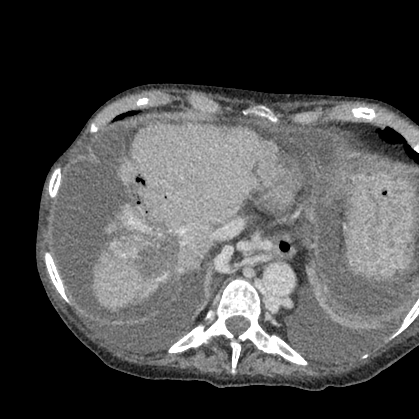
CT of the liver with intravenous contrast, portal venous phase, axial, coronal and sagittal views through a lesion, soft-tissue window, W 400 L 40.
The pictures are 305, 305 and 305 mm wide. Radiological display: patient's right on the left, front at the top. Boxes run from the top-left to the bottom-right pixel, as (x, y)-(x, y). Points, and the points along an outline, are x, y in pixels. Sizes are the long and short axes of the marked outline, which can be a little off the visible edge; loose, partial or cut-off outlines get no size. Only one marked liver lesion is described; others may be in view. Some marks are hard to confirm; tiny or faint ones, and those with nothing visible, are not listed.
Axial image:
This slice shows a hypoattenuating mass in the right hepatic lobe. It measures about 55 HU against about 95 HU in the liver around it. It enhances only in part, measuring from about 30 to 110 HU. It lies at (154, 258).
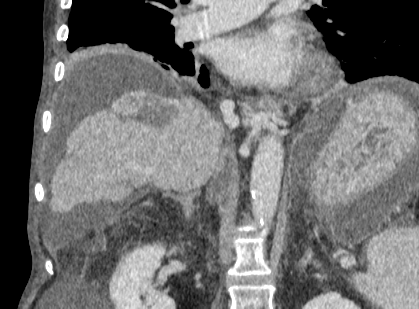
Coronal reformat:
47 x 26 mm. Its edge follows (135, 91) (154, 93) (155, 95) (162, 96) (166, 99) (171, 100) (176, 104) (178, 110) (177, 116) (164, 127) (155, 128) (136, 120) (133, 113) (114, 113) (116, 103) (118, 102) (117, 97) (125, 97) (129, 93).
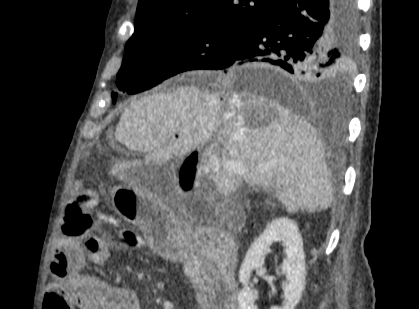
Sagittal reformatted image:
32 x 25 mm. Its outline runs through (245, 93) (251, 93) (252, 95) (261, 96) (269, 100) (277, 110) (277, 118) (271, 123) (264, 125) (263, 127) (247, 127) (244, 124) (243, 118) (239, 112) (238, 104) (236, 102) (238, 101) (239, 97) (244, 95).
Summary: Hypoattenuating mass in the right hepatic lobe.